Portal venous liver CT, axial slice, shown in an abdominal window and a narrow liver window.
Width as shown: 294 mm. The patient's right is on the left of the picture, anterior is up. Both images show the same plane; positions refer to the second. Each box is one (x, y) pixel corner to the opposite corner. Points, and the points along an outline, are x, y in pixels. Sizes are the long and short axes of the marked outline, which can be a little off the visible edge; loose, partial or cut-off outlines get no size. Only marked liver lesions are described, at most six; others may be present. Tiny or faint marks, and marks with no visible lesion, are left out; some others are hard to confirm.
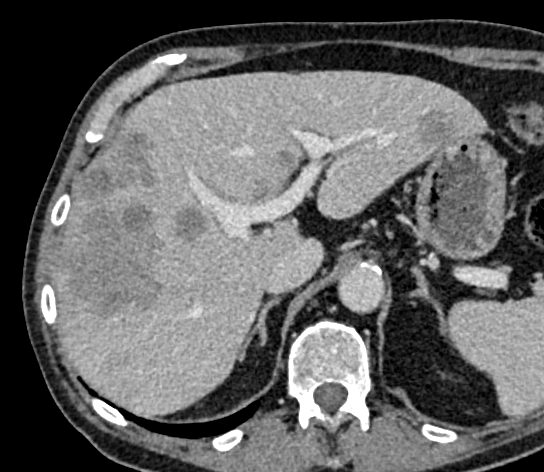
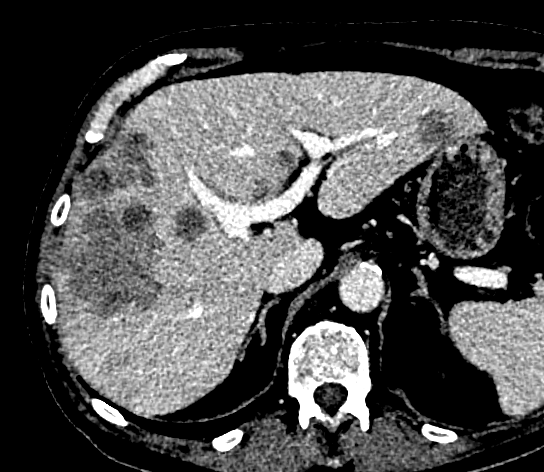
There are five marked areas on this slice; they are parts of four liver lesions. (1a) Lobulated hypoattenuating part, 10.3 x 5.8 cm overall, in the right liver lobe, within (58, 131) to (161, 315). (2) 2.2 x 2.0 cm round hypoattenuating focal lesion in the left lobe, within (416, 111) to (455, 144). (1b) Poorly enhancing, hypoattenuating part, 2.0 x 1.8 cm, in the right hepatic lobe, within (174, 206) to (206, 241). (3) Rounded hypoattenuating, poorly enhancing lesion, 1.0 x 0.9 cm, in the left lobe, within (277, 151) to (295, 168). (4) 1.0 x 0.9 cm rounded hypoattenuating focal lesion in the liver, within (254, 181) to (269, 198). Part 1a is hypoattenuating to the liver parenchyma by about 35 HU (65 versus 100 HU). It could be a cluster of lesions or two adjacent lesions that have merged.